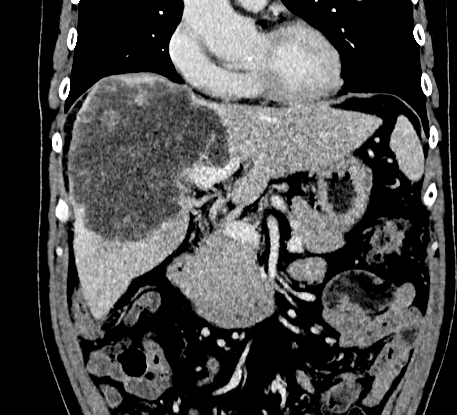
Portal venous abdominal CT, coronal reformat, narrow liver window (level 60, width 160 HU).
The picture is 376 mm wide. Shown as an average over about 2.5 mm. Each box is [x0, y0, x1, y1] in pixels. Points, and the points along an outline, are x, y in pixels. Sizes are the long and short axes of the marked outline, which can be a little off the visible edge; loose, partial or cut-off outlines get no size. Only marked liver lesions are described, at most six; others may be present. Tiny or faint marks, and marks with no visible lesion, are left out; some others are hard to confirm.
- Findings: Large hypoattenuating, poorly enhancing lesion mainly in the right lobe.
- Appearance: It measures about 35 HU against about 85 HU in the liver around it.
- Position: (134, 139).
- Impression: Large hypoattenuating, poorly enhancing lesion mainly in the right lobe on this plane.